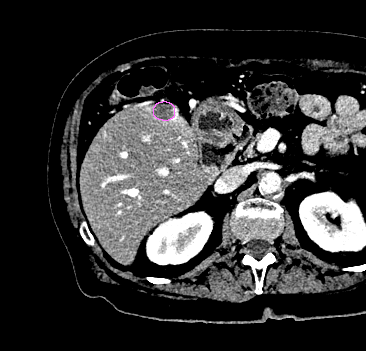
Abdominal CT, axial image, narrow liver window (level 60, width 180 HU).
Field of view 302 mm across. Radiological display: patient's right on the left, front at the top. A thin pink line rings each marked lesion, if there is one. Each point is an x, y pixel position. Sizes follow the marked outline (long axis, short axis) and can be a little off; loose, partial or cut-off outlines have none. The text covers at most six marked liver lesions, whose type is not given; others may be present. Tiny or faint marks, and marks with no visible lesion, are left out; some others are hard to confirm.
- Findings: Hypoattenuating focal lesion in the right liver lobe, toward the front, abutting the liver capsule, about 17 by 15 mm.
- Appearance: It measures about 50 HU against about 80 HU in the liver around it.
- Impression: Hypoattenuating focal lesion in the right liver lobe, up to 1.7 cm here.